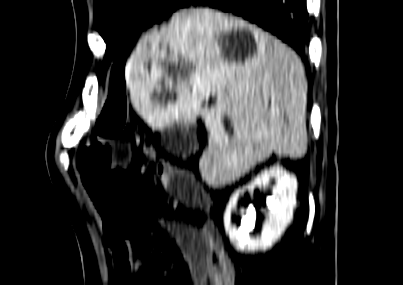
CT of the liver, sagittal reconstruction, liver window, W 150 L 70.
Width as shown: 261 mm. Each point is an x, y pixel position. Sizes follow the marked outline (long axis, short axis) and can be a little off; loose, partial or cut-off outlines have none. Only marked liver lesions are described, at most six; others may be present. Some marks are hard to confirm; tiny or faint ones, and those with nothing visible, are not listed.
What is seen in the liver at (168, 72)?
Lobulated hypoattenuating mass lesion in the right hepatic lobe. It is hypoattenuating to the liver parenchyma by about 35 HU (70 versus 105 HU). Its attenuation is heterogeneous, from about 40 to 110 HU. It could be a cluster of lesions or two adjacent lesions that have merged.
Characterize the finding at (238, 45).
Hypoattenuating lesion in the right hepatic lobe, about 2.8 x 2.5 cm. Its attenuation is about 30 HU; the adjacent liver is about 100 HU.